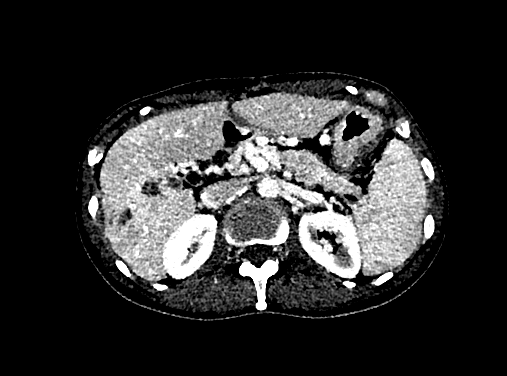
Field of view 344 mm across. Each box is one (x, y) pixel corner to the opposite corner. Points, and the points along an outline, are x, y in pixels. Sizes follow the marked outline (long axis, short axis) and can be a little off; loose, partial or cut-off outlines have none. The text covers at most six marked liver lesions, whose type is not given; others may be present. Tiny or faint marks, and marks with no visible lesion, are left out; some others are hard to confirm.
CT of the upper abdomen, transverse slice, narrow liver window (level 120, width 160 HU).
FINDINGS: This slice shows two marked liver lesions. (1) Hypoattenuating lesion, in the right liver lobe, at (121, 218). (2) Rounded hypoattenuating focal lesion in the right liver lobe, at (151, 188). This slice passes near its upper end.
Conclusion: Two liver lesions in the right lobe on this slice.